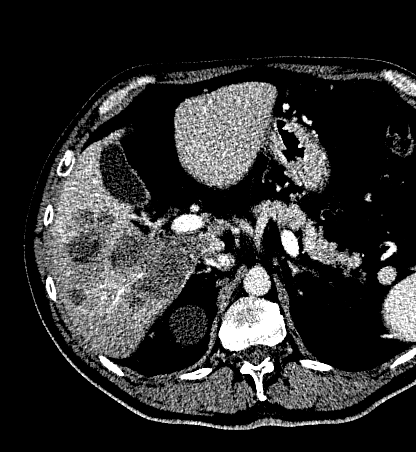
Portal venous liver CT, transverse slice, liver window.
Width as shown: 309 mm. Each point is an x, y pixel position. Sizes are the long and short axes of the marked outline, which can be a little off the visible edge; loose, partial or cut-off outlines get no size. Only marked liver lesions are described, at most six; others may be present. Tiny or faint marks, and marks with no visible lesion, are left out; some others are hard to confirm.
On this image: This slice shows two marked liver lesions. (1) Large poorly enhancing, hypoattenuating mass mostly in the right hepatic lobe, at (160, 269). (2) 1.3 x 1.1 cm hypoattenuating lesion in the right hepatic lobe, toward the back, at (76, 296). Lesion 1's attenuation is about 50 HU; the adjacent liver is about 85 HU. It may consist of adjoining lesions.
Impression: Multiple liver lesions in the right lobe.